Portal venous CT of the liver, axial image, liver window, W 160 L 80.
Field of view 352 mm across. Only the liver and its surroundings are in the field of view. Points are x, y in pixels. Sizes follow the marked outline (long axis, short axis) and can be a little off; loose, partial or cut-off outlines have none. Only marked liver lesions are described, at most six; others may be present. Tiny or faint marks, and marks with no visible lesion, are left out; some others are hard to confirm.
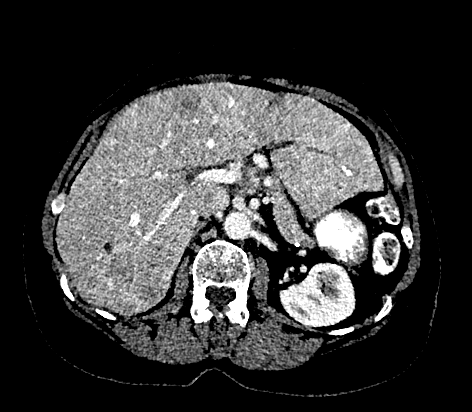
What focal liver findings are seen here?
At least three marked liver lesions are seen on this slice. (1) Lobulated mildly hypoattenuating lesion, in the right hepatic lobe, posteriorly, at (150, 286). (2) Faintly hypoattenuating focal lesion, 2.6 x 2.4 cm, in the left lobe, at (186, 102). (3) 0.6 cm hypoattenuating focal lesion in the right hepatic lobe, at (107, 247). At this size, lesion 3 is too small to characterize.
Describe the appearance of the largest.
Lesion 1 measures about 85 HU against about 100 HU in the liver around it. Its outline is notched, as when neighboring lesions touch.